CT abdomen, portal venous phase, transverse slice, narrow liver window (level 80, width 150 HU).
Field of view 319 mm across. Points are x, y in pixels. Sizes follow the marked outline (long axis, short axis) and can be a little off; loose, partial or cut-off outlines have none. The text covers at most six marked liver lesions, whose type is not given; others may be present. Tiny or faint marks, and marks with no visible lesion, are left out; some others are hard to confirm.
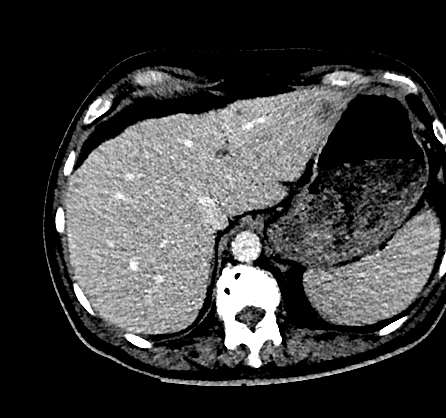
- Findings: There is a hypoattenuating lesion in the left hepatic lobe, measuring about 15 x 12 mm.
- Appearance: Its attenuation is about 60 HU; the adjacent liver is about 90 HU.
- Impression: Hypoattenuating lesion, 1.5 cm, in the left hepatic lobe.